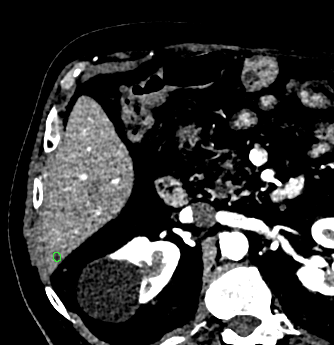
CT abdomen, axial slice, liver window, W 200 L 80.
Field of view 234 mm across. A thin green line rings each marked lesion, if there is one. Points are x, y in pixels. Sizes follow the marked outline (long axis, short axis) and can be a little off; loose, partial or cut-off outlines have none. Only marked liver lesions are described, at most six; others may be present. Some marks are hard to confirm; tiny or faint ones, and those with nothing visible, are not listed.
FINDINGS: There is a hypoattenuating lesion in the right lobe, toward the back, measuring about 6 x 4 mm. At this size it is too small to characterize.
Summary: Hypoattenuating lesion, 6 mm, in the right lobe.